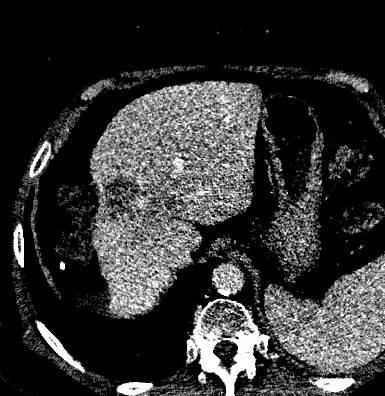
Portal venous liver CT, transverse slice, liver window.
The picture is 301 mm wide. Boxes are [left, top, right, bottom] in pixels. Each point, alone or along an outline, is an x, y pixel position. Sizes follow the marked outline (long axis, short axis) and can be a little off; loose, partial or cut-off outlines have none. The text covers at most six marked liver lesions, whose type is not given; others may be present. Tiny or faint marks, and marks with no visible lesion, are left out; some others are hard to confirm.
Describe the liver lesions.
There is a poorly enhancing, hypoattenuating mass in the liver, measuring about 3.3 x 2.6 cm.
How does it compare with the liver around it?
It measures about 60 HU against about 110 HU in the liver around it.
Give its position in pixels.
Its outline runs through 119,178 123,178 133,183 136,186 137,192 127,213 113,219 108,215 106,210 104,203 104,188 109,182.